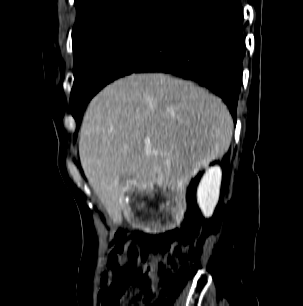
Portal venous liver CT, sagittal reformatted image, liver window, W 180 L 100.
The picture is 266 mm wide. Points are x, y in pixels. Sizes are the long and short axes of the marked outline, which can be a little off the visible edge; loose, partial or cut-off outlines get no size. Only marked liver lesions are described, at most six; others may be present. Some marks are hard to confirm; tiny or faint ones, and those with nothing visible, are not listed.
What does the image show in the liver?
There is a hypoattenuating lesion in the right lobe, abutting the liver capsule.
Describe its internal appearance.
It is hypoattenuating to the liver parenchyma by about 45 HU (65 versus 110 HU). It is partially enhancing, ranging from about 30 to 95 HU.
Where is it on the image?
Position: (150, 208).